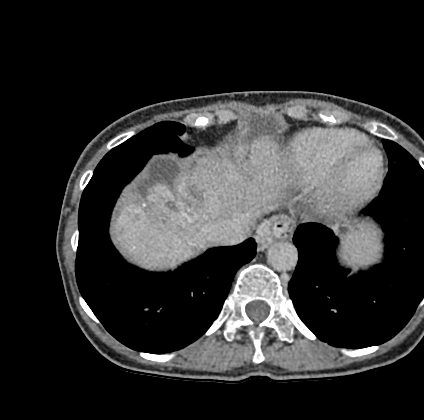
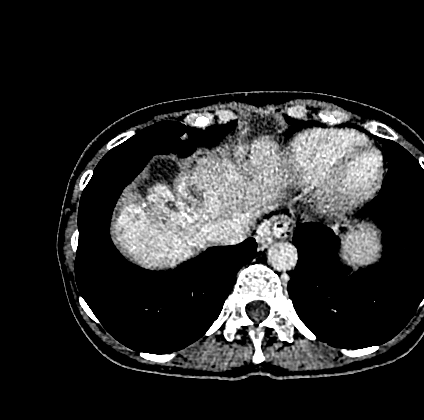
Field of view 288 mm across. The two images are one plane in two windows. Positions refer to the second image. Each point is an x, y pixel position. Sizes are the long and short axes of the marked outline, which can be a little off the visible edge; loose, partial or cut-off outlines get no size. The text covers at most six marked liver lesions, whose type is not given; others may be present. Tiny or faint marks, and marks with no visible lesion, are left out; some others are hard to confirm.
Abdominal CT, portal venous phase, transverse slice, soft-tissue window, then liver window.
FINDINGS: A mildly hypoattenuating lesion is seen mainly in the right lobe. This slice passes near its upper end. Its attenuation is about 90 HU; the adjacent liver is about 105 HU. It enhances unevenly, from about 50 to 125 HU. Location on the image: (182, 197).
Summary: Mildly hypoattenuating lesion mainly in the right lobe on this slice.